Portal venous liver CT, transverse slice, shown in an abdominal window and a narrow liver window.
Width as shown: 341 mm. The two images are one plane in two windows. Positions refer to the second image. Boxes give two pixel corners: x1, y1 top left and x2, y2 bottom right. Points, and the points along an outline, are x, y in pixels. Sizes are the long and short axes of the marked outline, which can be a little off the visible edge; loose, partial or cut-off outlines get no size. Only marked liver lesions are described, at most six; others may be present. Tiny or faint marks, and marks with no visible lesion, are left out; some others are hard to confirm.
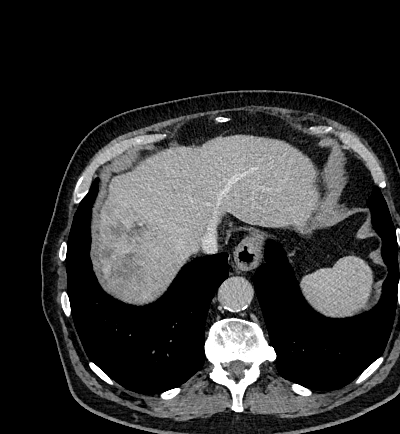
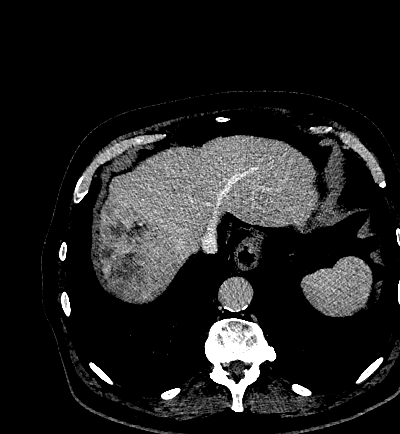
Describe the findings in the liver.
Large lobulated hypoattenuating lesion in the right liver lobe. This slice passes near its upper end.
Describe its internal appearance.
It is hypoattenuating to the liver parenchyma by about 20 HU (70 versus 90 HU). It may consist of adjoining lesions.
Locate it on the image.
Position: (127, 261).